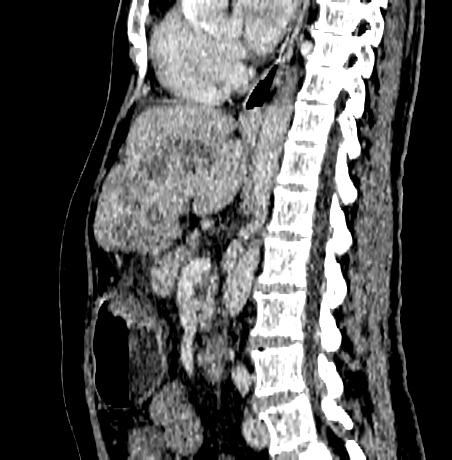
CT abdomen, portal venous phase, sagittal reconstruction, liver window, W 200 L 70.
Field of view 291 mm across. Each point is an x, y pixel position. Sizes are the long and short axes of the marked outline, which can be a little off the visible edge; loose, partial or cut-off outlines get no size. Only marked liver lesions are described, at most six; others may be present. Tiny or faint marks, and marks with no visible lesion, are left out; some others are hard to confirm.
Large hypoattenuating lesion mostly in the left hepatic lobe. It measures about 70 HU against about 90 HU in the liver around it. It shows heterogeneous contrast enhancement, from about 40 to 100 HU. It may consist of adjoining lesions. Position: (137, 217).